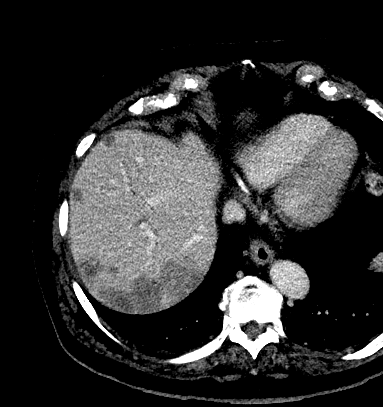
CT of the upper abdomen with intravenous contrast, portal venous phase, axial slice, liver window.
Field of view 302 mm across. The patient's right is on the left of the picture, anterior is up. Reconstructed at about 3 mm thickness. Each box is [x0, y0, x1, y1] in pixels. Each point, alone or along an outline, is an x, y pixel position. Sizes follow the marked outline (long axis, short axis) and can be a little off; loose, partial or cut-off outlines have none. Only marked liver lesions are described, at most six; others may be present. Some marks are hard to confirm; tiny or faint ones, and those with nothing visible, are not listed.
On this image: This slice shows four marked areas, which belong to three liver lesions. (1a) Lobulated hypoattenuating part in the right lobe, subcapsular, 87 x 30 mm overall, outline 185,258 191,260 196,266 204,271 201,280 193,289 181,297 165,297 159,306 153,310 127,310 114,303 103,300 97,294 100,287 124,289 138,277 155,278 160,274 165,264 170,261 175,262. (1b) Hypoattenuating part, in the right liver lobe, toward the back, at (92, 271). (2) Rounded hypoattenuating, poorly enhancing lesion, 10 x 9 mm, in the right lobe, outline 74,190 79,190 81,192 82,197 78,201 72,198 72,193. (3) Round hypoattenuating, poorly enhancing lesion, in the right lobe, toward the front, at (108, 139). This slice passes near its upper end. Part 1a is hypoattenuating to the liver parenchyma by about 35 HU (65 versus 100 HU). Its outline is notched, as when neighboring lesions touch.
IMPRESSION: Multiple liver lesions in the right lobe, up to 8.7 cm here. All are hypoattenuating to the liver.